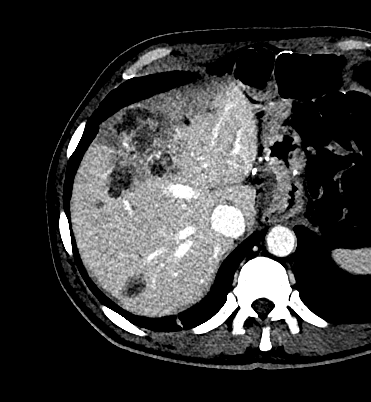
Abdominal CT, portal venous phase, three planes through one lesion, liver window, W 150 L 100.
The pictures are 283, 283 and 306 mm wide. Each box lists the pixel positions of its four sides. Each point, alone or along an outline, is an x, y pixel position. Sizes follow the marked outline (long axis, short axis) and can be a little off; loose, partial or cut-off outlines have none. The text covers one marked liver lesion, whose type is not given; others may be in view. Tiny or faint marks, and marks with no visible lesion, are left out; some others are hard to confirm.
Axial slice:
A hypoattenuating lesion is seen in the right lobe, toward the back; it measures about 1.9 x 1.5 cm on this slice. It measures about 70 HU against about 120 HU in the liver around it. Its edge follows (134, 275) (140, 275) (145, 282) (145, 286) (140, 293) (129, 296) (123, 292) (123, 288) (126, 281).
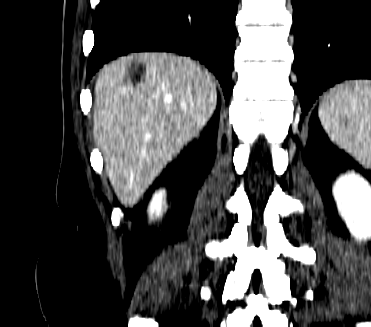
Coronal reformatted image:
2.2 x 1.6 cm. Its edge follows (132, 59) (138, 59) (138, 62) (144, 63) (145, 67) (144, 78) (142, 79) (142, 82) (137, 82) (136, 86) (132, 86) (131, 82) (125, 82) (124, 78) (126, 67) (128, 66) (128, 63) (132, 62).
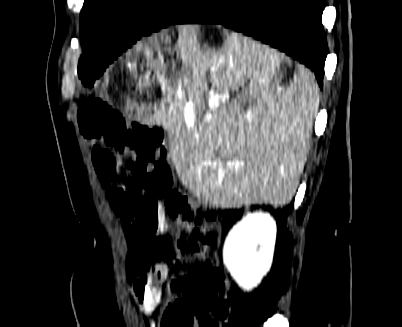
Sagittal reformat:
2.2 x 1.5 cm. Its outline runs through (283, 59) (288, 59) (289, 63) (295, 63) (296, 67) (293, 78) (290, 79) (290, 82) (286, 83) (286, 86) (280, 86) (280, 83) (277, 82) (277, 79) (275, 78) (277, 67) (279, 66) (279, 63) (283, 62).
Conclusion: The lesion is 1.8 x 1.7 x 2.1 cm in extent (transverse x anteroposterior x craniocaudal), about 2.7 mL.